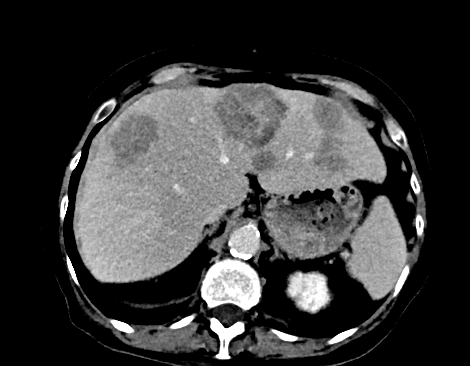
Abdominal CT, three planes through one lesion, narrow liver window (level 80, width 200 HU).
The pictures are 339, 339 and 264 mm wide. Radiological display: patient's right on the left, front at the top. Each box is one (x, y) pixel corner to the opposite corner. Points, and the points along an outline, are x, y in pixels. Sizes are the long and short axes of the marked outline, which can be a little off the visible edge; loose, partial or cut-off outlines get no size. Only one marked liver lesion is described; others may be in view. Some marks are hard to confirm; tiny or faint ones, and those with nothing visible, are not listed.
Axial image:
There is a lobulated hypoattenuating mass in the left hepatic lobe, subcapsular, measuring about 6.6 x 4.8 cm overall. It is hypoattenuating to the liver parenchyma by about 30 HU (75 versus 105 HU). It could be a cluster of lesions or two adjacent lesions that have merged. Position: (214, 84) to (286, 172).
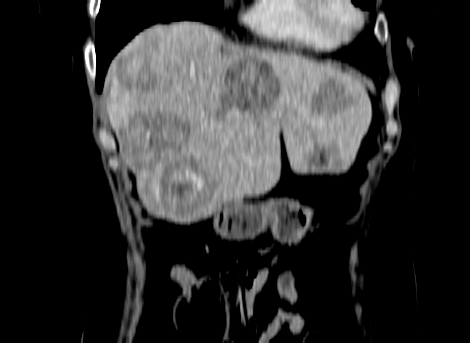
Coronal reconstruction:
5.5 x 4.4 cm. Its bounding box is (217, 56) to (279, 117).
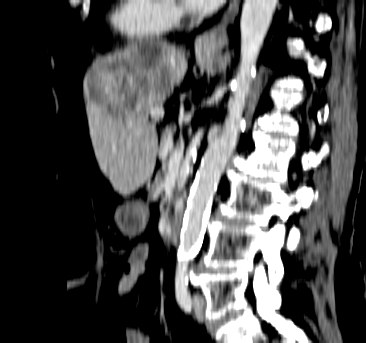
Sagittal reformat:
6.6 x 4.5 cm overall. Its bounding box is (85, 38) to (172, 117).
Summary: The lesion has a longest axial diameter of 66 mm over all slices, spans 62 mm from top to bottom and holds about 69 mL.